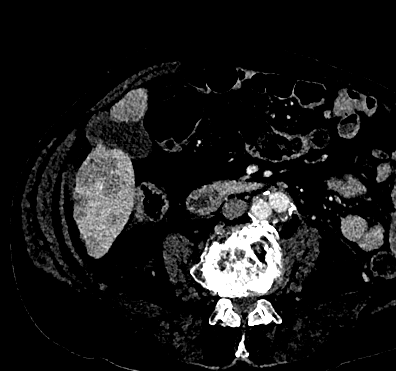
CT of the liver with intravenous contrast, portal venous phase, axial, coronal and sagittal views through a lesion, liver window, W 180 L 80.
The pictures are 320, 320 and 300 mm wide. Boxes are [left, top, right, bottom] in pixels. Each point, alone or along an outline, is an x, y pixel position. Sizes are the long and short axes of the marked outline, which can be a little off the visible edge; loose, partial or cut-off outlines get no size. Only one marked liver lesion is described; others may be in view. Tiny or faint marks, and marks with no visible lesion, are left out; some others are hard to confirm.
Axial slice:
There is a hypoattenuating lesion in the right hepatic lobe, abutting the liver capsule, measuring about 1.8 x 1.0 cm. Its attenuation is about 65 HU; the adjacent liver is about 100 HU. Position: [73, 193, 85, 214].
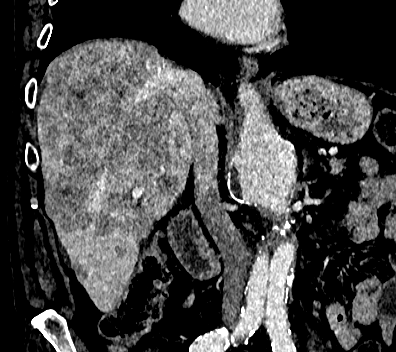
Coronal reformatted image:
1.4 x 0.9 cm. It lies within [73, 263, 85, 278].
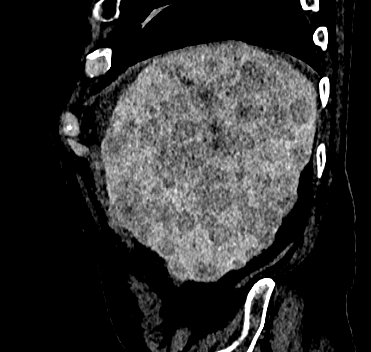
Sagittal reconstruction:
1.8 x 1.2 cm. Its bounding box is [195, 263, 215, 278].
Summary: The lesion has a longest axial diameter of 18 mm over all slices, spans 13 mm from top to bottom and holds about 1.2 mL.